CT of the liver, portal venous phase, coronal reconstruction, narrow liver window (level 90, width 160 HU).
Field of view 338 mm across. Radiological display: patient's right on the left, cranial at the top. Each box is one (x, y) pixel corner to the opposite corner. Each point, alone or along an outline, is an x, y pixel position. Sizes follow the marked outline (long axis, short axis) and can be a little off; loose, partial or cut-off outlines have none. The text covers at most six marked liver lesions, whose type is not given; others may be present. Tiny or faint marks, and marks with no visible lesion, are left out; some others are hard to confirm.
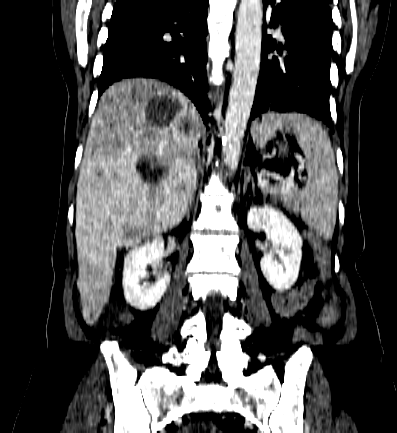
- Findings: Five marked liver lesions are seen on this plane. (1) Hypoattenuating, poorly enhancing mass, 33 by 27 mm, mostly in the right hepatic lobe, within (146, 95) to (181, 126). (2) Round hypoattenuating lesion, 30 by 27 mm, in the right hepatic lobe, within (137, 155) to (169, 186). (3) 17 by 15 mm hypoattenuating focal lesion in the liver, within (178, 116) to (194, 133). (4) 17 by 14 mm hypoattenuating lesion in the right hepatic lobe, within (124, 225) to (143, 239). (5) Hypoattenuating lesion, in the right liver lobe, at (99, 174).
- Appearance: Lesion 1 measures about 40 HU against about 90 HU in the liver around it.
- Impression: Five liver lesions, the largest 3.3 cm on this plane. All are hypoattenuating to the liver.